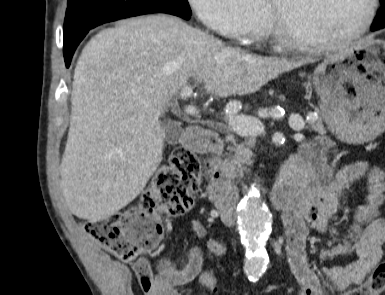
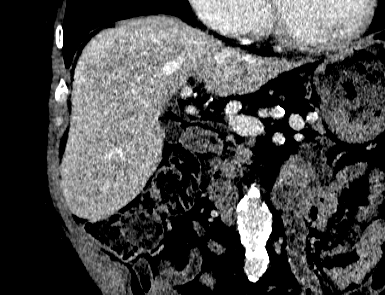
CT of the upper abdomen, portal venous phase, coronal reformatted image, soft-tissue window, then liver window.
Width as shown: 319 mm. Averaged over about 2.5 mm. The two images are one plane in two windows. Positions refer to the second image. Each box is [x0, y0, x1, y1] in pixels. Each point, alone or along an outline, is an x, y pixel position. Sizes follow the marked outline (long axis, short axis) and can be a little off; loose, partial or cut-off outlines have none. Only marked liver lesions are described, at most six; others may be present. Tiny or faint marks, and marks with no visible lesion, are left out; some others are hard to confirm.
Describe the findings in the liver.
A hypoattenuating focal lesion is seen in the liver; it measures about 8 mm on this plane. At this size it is too small to characterize.
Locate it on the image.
Its outline runs through 190,76 195,78 195,82 192,85 189,85 187,82.